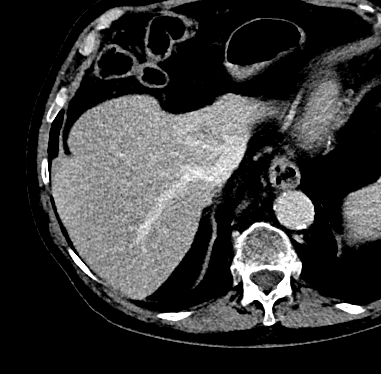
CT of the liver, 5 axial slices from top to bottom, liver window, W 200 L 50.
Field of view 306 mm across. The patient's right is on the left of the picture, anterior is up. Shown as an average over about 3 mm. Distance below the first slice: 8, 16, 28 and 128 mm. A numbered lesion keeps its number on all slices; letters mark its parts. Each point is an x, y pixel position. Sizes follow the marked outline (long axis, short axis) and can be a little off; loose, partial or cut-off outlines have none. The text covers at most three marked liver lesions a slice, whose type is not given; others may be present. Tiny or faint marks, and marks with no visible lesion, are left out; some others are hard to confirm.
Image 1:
(1) A lesion is seen in the liver. This slice passes near its upper end. Location on the image: (214, 127).
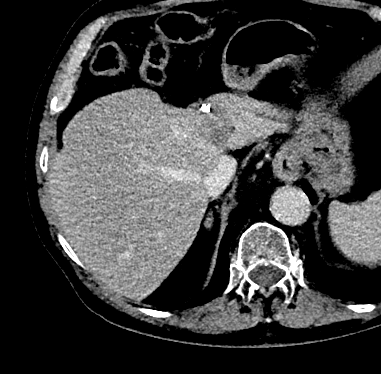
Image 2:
(1) There is a round hypoattenuating lesion in the liver, measuring about 2.9 x 2.8 cm. It is hypoattenuating to the liver parenchyma by about 25 HU (55 versus 80 HU).
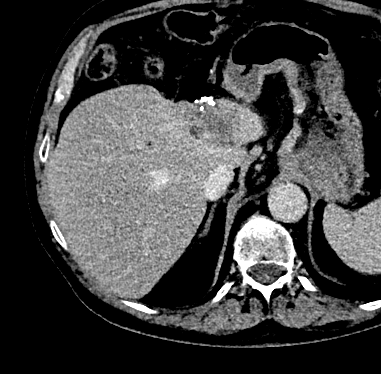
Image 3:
(1) A round hypoattenuating mass lesion is seen in the liver; it measures about 3.7 x 3.2 cm on this slice. Its attenuation is about 50 HU; the adjacent liver is about 80 HU.
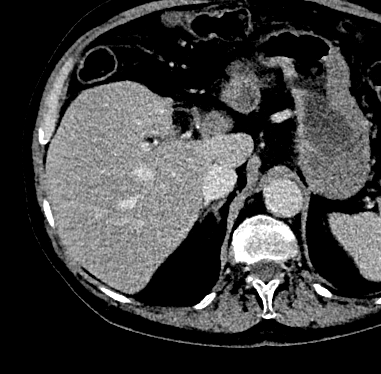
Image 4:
(1) There is a hypoattenuating lesion in the liver, subcapsular, measuring about 2.3 x 1.8 cm. It is hypoattenuating to the liver parenchyma by about 20 HU (50 versus 70 HU). Location on the image: (212, 123).
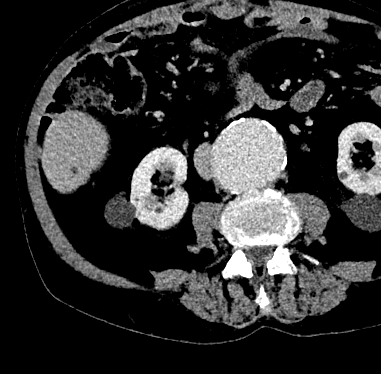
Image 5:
(2) A hypoattenuating lesion is seen in the right liver lobe; it measures about 0.6 cm on this slice. At this size it is too small to characterize. It lies at (74, 170).
Summary: Two marked liver lesions are seen on these slices.